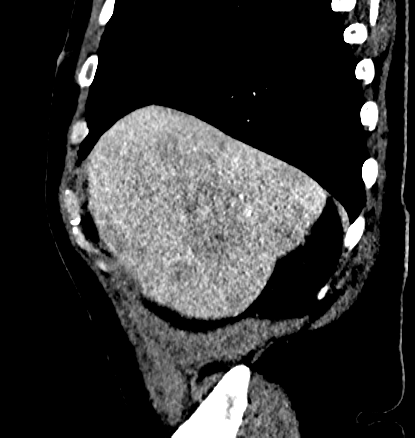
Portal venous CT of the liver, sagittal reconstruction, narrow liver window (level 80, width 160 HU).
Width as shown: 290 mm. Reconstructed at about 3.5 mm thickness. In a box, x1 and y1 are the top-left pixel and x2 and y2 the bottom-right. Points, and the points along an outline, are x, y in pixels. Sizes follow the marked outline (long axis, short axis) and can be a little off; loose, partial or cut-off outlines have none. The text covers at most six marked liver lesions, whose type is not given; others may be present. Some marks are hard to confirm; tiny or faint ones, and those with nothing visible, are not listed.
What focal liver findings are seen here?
At least five marked liver lesions are seen on this plane. (1) Large mildly hypoattenuating lesion, in the right hepatic lobe, at (223, 231). (2) Mildly hypoattenuating focal lesion, in the right hepatic lobe, at (283, 237). (3) Round hypoattenuating focal lesion, 21 by 19 mm, in the right lobe, outline 164,132 172,133 177,139 178,158 171,159 170,161 162,161 154,151 154,144 158,136. (4) Mildly hypoattenuating focal lesion in the liver, at (111, 233). (5) 15 by 13 mm rounded hypoattenuating lesion in the right hepatic lobe, outline 178,262 185,263 189,266 190,271 187,278 172,278 175,269 175,263.
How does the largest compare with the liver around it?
Lesion 1 measures about 85 HU against about 100 HU in the liver around it.